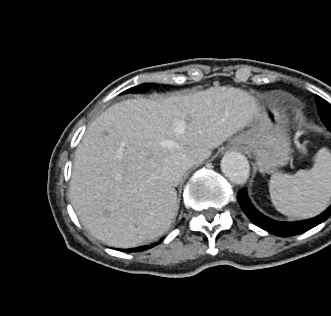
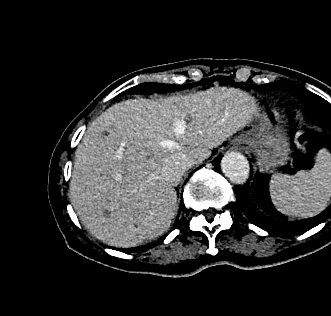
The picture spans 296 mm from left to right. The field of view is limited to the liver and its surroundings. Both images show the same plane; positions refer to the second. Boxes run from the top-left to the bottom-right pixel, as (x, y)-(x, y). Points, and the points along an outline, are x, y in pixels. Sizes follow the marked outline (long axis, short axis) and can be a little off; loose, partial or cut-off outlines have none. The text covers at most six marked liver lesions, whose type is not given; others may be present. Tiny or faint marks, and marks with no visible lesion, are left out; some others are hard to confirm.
Portal venous liver CT, axial slice, soft-tissue window, then liver window.
{"findings": "This slice shows two marked liver lesions. (1) Hypoattenuating lesion, 0.6 cm, in the right lobe, posteriorly, within (104, 210)-(109, 216). (2) Hypoattenuating lesion, 0.5 cm, in the right hepatic lobe, within (103, 131)-(108, 135). Both are too small to characterize.", "impression": "Two liver lesions in the right lobe, the largest 6 mm on this slice."}